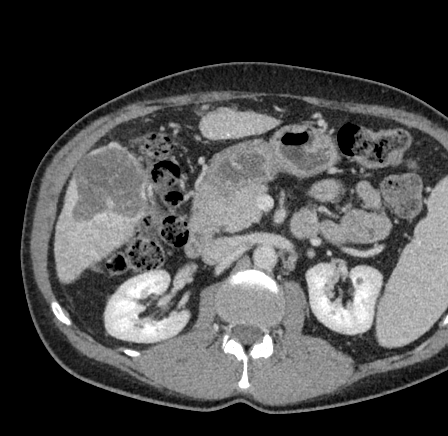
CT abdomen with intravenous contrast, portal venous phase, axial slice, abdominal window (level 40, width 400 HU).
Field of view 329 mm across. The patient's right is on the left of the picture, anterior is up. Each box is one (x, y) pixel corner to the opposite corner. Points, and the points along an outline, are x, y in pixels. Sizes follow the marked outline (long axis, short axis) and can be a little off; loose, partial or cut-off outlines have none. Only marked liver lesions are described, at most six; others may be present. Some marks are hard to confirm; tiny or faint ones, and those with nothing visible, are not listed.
A large poorly enhancing, hypoattenuating mass lesion is seen in the right liver lobe. This slice passes near its lower end. It measures about 35 HU against about 115 HU in the liver around it. Location on the image: (107, 179).